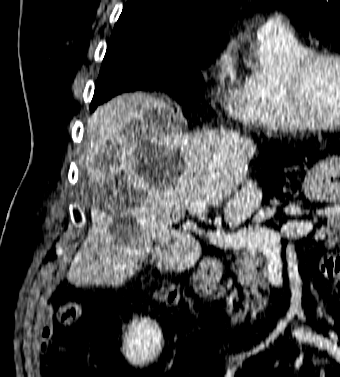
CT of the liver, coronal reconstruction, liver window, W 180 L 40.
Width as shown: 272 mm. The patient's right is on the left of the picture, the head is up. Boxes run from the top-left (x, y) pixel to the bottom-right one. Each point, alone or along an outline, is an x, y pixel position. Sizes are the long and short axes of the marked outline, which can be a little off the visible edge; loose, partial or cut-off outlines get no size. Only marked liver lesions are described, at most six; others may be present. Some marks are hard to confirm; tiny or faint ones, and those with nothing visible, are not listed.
On this image: A large hypoattenuating lesion is seen mostly in the right hepatic lobe. Its attenuation is about 25 HU; the adjacent liver is about 65 HU. Its outline is notched, as when neighboring lesions touch. Location on the image: (150, 157).
Impression: Large hypoattenuating lesion mostly in the right hepatic lobe.